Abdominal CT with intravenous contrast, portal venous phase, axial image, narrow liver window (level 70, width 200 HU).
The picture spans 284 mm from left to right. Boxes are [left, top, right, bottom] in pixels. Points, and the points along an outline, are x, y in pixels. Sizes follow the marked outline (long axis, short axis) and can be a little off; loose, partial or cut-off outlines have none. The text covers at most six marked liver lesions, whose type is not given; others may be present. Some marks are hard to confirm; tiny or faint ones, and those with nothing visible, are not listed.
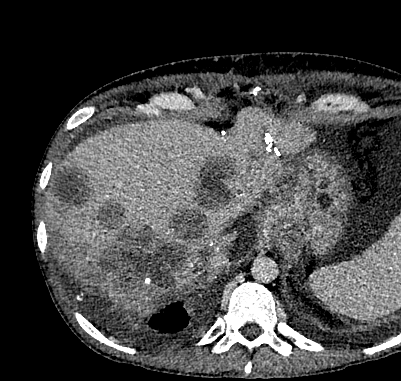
There are four marked areas on this slice; they are parts of two liver lesions. (1a) Poorly enhancing, hypoattenuating part, 123 x 73 mm overall, mainly in the right lobe, within [97, 156, 236, 294]. (2) Rounded poorly enhancing, hypoattenuating mass lesion, 32 x 30 mm, in the right liver lobe, outline 68,166 75,166 79,168 87,176 91,192 90,196 83,204 67,209 60,209 57,207 52,194 51,182 54,173 58,169. (1b) Hypoattenuating part, in the liver, at (203, 256). (1c) Hypoattenuating part, in the left liver lobe, at (254, 157). Part 1a measures about 45 HU against about 80 HU in the liver around it. It may consist of adjoining lesions.